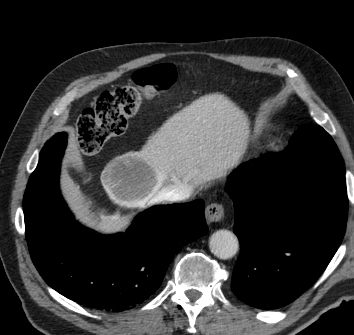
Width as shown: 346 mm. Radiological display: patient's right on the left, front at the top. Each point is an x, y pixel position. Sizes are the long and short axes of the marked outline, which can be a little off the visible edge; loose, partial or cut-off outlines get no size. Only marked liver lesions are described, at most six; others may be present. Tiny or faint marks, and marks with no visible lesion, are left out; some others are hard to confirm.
Portal venous abdominal CT, transverse slice, abdominal window (level 50, width 400 HU).
A poorly enhancing, hypoattenuating mass is seen in the liver; it measures about 54 by 43 mm on this slice. It is hypoattenuating to the liver parenchyma by about 60 HU (50 versus 110 HU).